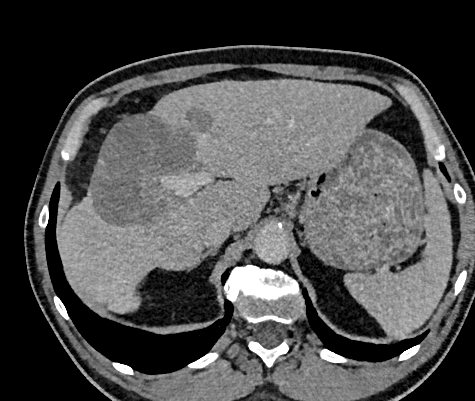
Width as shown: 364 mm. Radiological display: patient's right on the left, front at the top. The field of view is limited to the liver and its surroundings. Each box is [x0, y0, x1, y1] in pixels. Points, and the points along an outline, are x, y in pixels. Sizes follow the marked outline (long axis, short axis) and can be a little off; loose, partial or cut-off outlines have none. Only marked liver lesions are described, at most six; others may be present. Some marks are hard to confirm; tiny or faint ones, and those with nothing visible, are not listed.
CT of the liver with intravenous contrast, portal venous phase, axial image, soft-tissue window, W 360 L 60.
One marked liver lesion appears as two separate parts on this slice. (1a) Poorly enhancing, hypoattenuating part, 96 x 69 mm, mainly in the right lobe, subcapsular, within [91, 115, 194, 225]. (1b) Poorly enhancing, hypoattenuating part, 21 x 18 mm, in the liver, within [187, 108, 213, 131]. Part 1a's attenuation is about 45 HU; the adjacent liver is about 90 HU.